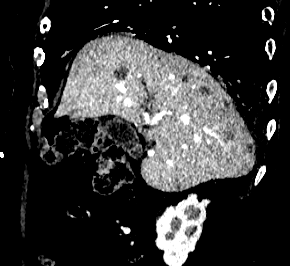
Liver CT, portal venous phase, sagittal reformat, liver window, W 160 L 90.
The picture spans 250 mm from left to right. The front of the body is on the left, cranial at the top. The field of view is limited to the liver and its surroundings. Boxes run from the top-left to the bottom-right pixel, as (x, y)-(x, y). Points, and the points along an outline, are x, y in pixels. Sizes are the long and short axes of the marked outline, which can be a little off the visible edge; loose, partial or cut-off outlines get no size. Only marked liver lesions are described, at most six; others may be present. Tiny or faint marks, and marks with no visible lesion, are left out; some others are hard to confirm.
Description: At least seven marked liver lesions are seen on this plane. (1) 13 by 11 mm rounded poorly enhancing, hypoattenuating lesion in the right lobe, outline (120, 66) (124, 66) (127, 70) (126, 75) (123, 79) (117, 79) (114, 73) (116, 68). (2) 8 mm hypoattenuating lesion in the right hepatic lobe, toward the back, outline (229, 131) (232, 131) (234, 133) (233, 138) (231, 139) (228, 139) (226, 136) (226, 133). (3) Hypoattenuating lesion, in the right lobe, toward the back, at (204, 90). Only its margin lies in this plane. (4) Hypoattenuating focal lesion, 8 by 6 mm, in the right hepatic lobe, toward the back, within (247, 144)-(253, 151). (5) Hypoattenuating lesion, 7 mm, in the right hepatic lobe, outline (185, 74) (187, 74) (188, 77) (186, 81) (183, 81) (182, 76). (6) 5 mm hypoattenuating lesion in the right lobe, within (175, 184)-(180, 188). Lesions 4, 5 and 6 are too small to characterize. Lesion 1 measures about 60 HU against about 125 HU in the liver around it. It is well circumscribed.
IMPRESSION: Multiple liver lesions in the right lobe, up to 1.3 cm here. All are hypoattenuating to the liver.